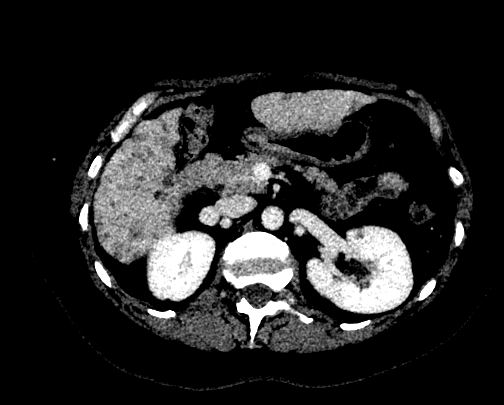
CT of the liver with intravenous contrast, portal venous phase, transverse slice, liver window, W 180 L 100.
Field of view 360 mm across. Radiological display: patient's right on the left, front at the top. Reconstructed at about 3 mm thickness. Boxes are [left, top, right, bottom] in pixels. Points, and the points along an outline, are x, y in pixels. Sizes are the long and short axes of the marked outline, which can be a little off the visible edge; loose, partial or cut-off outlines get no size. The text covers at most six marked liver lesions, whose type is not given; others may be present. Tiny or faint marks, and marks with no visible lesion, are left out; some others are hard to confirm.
{"findings": "Four marked liver lesions are seen on this slice. (1) Hypoattenuating lesion, in the right liver lobe, subcapsular, at (126, 253). (2) 0.9 cm hypoattenuating lesion in the right lobe, outline 133,227 139,227 141,229 141,235 137,238 131,236 130,230. (3) Hypoattenuating focal lesion, 0.9 cm, in the right lobe, outline 166,175 172,176 173,183 170,186 166,186 163,183 163,179. (4) Hypoattenuating lesion in the right lobe, at (158, 195). At this size, lesion 3 is too small to characterize.", "appearance": "Lesion 1 measures about 100 HU against about 120 HU in the liver around it.", "impression": "Multiple liver lesions in the right lobe. All are hypoattenuating to the liver."}